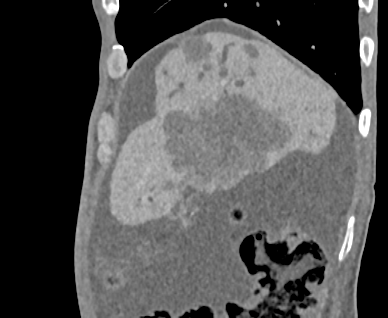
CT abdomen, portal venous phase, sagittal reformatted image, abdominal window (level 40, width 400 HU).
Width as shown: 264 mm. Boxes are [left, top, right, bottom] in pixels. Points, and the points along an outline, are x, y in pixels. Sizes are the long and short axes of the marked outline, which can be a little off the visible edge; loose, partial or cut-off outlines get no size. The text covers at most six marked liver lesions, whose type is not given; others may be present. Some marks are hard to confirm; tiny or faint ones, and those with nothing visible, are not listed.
FINDINGS: There are four marked areas on this plane; they are parts of three liver lesions. (1) Poorly enhancing, hypoattenuating lesion, 88 by 66 mm, in the right liver lobe, within [162, 91, 290, 187]. (2a) Poorly enhancing, hypoattenuating part, in the right lobe, at (197, 49). (2b) Ovoid hypoattenuating part, 11 by 8 mm, in the right lobe, within [244, 43, 257, 56]. (3) Hypoattenuating lesion, 7 mm, in the right hepatic lobe, within [164, 181, 174, 189]. Lesion 1's attenuation is about 45 HU; the adjacent liver is about 95 HU.
Impression: Multiple liver lesions in the right lobe, up to 8.8 cm here. All are hypoattenuating to the liver.